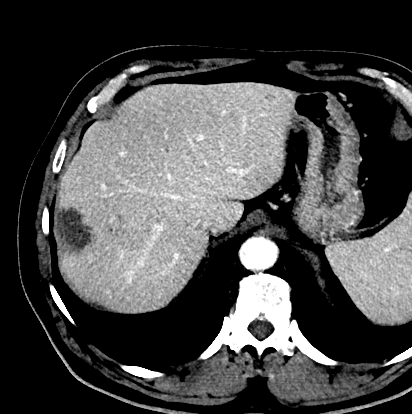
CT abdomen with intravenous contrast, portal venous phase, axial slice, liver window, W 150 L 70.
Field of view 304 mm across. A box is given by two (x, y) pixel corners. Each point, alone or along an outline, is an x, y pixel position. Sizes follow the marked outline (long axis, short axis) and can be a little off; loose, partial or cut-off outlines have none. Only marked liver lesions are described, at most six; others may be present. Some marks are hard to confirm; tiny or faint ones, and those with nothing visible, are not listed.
- Findings: This slice shows an oval hypoattenuating, poorly enhancing lesion in the right liver lobe, abutting the liver capsule. This slice passes near its upper end.
- Appearance: It measures about 35 HU against about 90 HU in the liver around it.
- Position: It lies at (73, 235).
- Impression: Oval hypoattenuating, poorly enhancing lesion in the right liver lobe on this slice.